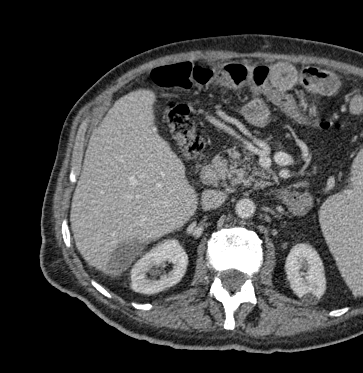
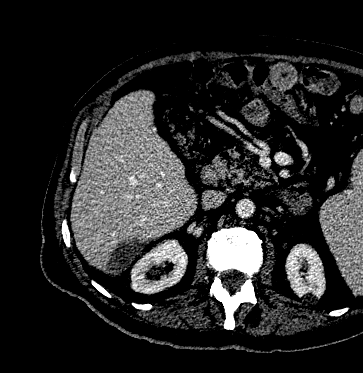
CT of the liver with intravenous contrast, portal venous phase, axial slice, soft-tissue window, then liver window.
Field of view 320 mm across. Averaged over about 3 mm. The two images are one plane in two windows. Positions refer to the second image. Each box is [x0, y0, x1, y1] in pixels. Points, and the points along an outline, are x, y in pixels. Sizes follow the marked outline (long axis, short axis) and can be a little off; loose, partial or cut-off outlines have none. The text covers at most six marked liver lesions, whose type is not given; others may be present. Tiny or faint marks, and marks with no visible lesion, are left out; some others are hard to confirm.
- Findings: There is a poorly enhancing, hypoattenuating mass in the right hepatic lobe, toward the back, abutting the liver capsule, measuring about 3.9 x 2.0 cm.
- Appearance: It is hypoattenuating to the liver parenchyma by about 60 HU (35 versus 95 HU).
- Position: It lies within [108, 238, 145, 270].
- Impression: Poorly enhancing, hypoattenuating mass in the right hepatic lobe, up to 3.9 cm here.